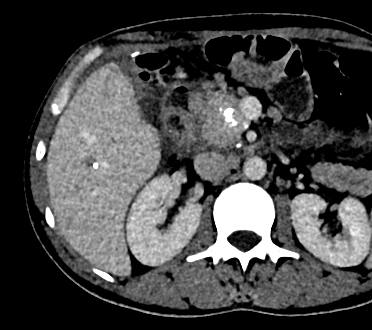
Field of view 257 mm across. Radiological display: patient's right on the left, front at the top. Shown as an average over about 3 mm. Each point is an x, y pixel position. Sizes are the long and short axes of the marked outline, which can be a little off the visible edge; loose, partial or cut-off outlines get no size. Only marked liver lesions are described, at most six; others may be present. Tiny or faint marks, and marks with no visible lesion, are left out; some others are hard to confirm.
CT abdomen with intravenous contrast, portal venous phase, transverse slice, liver window.
Findings: There is a hypoattenuating lesion in the right lobe. Location on the image: (89, 161).
IMPRESSION: Hypoattenuating lesion in the right lobe.